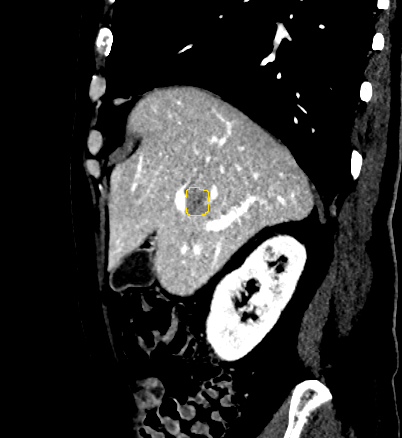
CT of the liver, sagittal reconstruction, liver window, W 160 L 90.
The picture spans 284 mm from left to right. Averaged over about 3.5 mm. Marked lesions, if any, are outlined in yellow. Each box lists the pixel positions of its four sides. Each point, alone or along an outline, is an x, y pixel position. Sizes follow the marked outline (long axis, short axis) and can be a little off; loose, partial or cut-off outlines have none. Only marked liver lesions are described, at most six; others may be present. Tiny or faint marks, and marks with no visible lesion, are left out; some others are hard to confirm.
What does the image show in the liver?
This plane shows a hypoattenuating focal lesion in the right hepatic lobe, about 20 by 18 mm.
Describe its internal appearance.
It measures about 85 HU against about 115 HU in the liver around it.